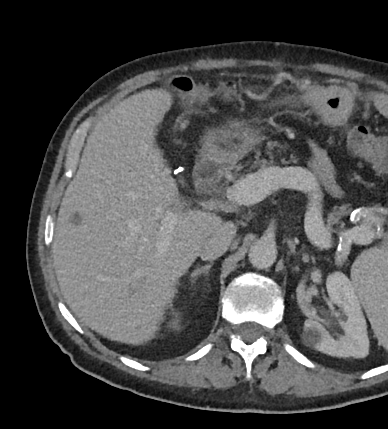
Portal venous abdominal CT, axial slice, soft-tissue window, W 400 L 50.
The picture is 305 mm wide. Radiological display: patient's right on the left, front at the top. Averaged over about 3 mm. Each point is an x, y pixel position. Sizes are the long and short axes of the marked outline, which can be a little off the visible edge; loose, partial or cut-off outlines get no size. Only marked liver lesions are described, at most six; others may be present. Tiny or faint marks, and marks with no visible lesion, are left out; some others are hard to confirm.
FINDINGS: Two marked liver lesions are seen on this slice. (1) Hypoattenuating lesion, 11 by 10 mm, in the right lobe, at (76, 219). (2) Hypoattenuating lesion in the right lobe, toward the back, at (132, 290). This slice passes near its upper end. Lesion 1 is hypoattenuating to the liver parenchyma by about 50 HU (25 versus 75 HU).
Summary: Two liver lesions in the right lobe on this slice.